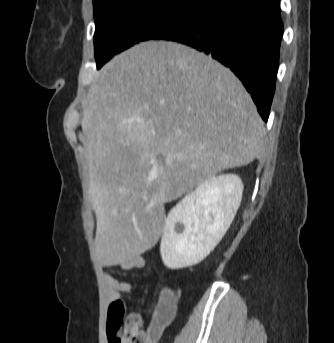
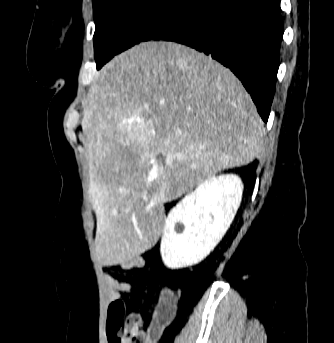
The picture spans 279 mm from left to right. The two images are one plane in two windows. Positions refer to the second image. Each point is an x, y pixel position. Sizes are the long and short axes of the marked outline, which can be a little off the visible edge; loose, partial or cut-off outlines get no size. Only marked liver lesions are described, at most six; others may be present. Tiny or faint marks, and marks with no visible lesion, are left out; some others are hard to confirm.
Abdominal CT, sagittal reformat, soft-tissue window, then liver window.
There are three marked areas on this plane; they are parts of two liver lesions. (1a) Slightly hypoattenuating part in the right hepatic lobe, at (121, 170). (1b) 24 by 24 mm rounded hyperattenuating part in the right liver lobe, at (132, 128). (2) Hypoattenuating focal lesion, 8 mm, in the right lobe, at (160, 157). At this size, lesion 2 is too small to characterize. Part 1a measures about 60 HU against about 75 HU in the liver around it.